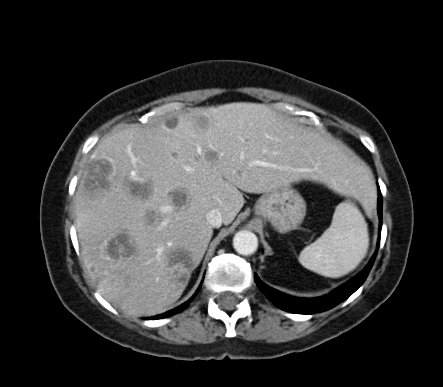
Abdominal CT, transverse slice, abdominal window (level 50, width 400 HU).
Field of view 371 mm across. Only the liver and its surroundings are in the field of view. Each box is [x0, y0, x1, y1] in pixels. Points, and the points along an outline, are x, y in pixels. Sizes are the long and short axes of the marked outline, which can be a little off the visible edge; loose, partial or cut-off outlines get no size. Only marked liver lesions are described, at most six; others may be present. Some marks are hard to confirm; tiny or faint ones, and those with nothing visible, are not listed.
Nine marked liver lesions are seen on this slice. (1) Large hypoattenuating lesion, in the right lobe, at (97, 177). (2) Hypoattenuating mass lesion, 31 x 24 mm, in the liver, subcapsular, outline 175,247 185,248 192,254 195,260 195,264 189,272 187,280 183,283 175,280 166,262 165,257 166,252 169,249. (3) Hypoattenuating lesion in the right hepatic lobe, toward the back, at (121, 246). This slice passes near its upper end. (4) 20 x 17 mm hypoattenuating focal lesion in the liver, outline 180,188 183,188 187,191 190,199 189,205 184,208 179,208 174,206 169,196 169,193 171,191. (5) 14 x 13 mm round hypoattenuating focal lesion in the left hepatic lobe, outline 200,115 206,117 209,122 208,126 204,129 199,129 194,127 194,119 195,117. (6) 12 x 11 mm rounded hypoattenuating focal lesion in the right lobe, outline 148,211 154,211 157,215 157,219 153,224 148,224 145,221 145,214. Lesion 1 is hypoattenuating to the liver parenchyma by about 55 HU (45 versus 100 HU). It is heterogeneous, ranging from about 25 to 85 HU. Its outline is notched, as when neighboring lesions touch.